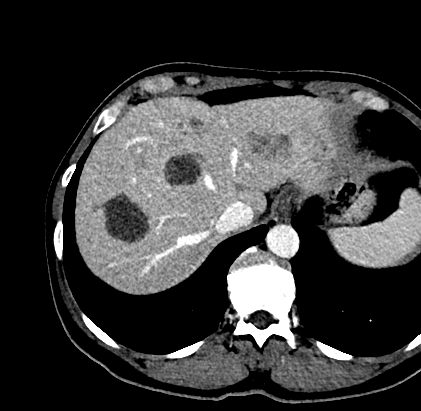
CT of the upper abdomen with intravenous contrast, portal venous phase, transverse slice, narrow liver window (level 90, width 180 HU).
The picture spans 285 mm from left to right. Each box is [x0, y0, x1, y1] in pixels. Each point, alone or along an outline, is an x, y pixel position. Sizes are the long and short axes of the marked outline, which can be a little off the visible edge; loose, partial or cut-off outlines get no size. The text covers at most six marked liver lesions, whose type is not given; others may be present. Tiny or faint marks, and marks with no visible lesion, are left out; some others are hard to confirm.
Four focal liver lesions are marked on this slice. (1) 3.5 x 2.7 cm hypoattenuating mass lesion in the right hepatic lobe, outline 119,195 124,195 147,217 148,230 141,238 135,241 129,242 116,238 109,234 106,229 103,206 107,201. (2) Poorly enhancing, hypoattenuating lesion, 2.8 x 2.3 cm, in the liver, outline 181,154 193,154 200,157 201,175 194,183 171,184 167,180 165,167 168,160 173,156. (3) 2.7 x 1.6 cm oval hypoattenuating lesion in the left hepatic lobe, outline 280,134 286,135 290,140 290,151 288,156 266,158 253,151 252,145 255,137 261,135. (4) Hypoattenuating lesion in the liver, at (195, 123). It is larger on the slices below. Lesion 1 measures about 35 HU against about 110 HU in the liver around it. It is well circumscribed.